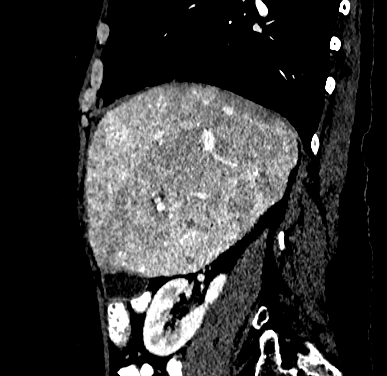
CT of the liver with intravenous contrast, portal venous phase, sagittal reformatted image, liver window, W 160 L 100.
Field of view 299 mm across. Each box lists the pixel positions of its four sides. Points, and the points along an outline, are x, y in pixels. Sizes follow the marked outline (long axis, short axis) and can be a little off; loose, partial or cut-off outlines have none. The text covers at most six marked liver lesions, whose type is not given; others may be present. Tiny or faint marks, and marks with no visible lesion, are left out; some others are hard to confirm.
- Findings: This plane shows at least four marked liver lesions. (1) Hypoattenuating mass lesion, in the right liver lobe, posteriorly, at (269, 185). (2) Hypoattenuating focal lesion, 1.3 x 1.0 cm, in the right liver lobe, outline (220, 138) (225, 140) (228, 145) (228, 149) (225, 154) (220, 154) (216, 150) (217, 141). (3) 1.0 x 0.7 cm ovoid hypoattenuating lesion in the liver, outline (184, 217) (189, 217) (194, 221) (195, 224) (193, 227) (187, 227) (184, 221). (4) Hypoattenuating focal lesion, 0.7 cm, in the right liver lobe, outline (188, 256) (192, 257) (193, 259) (191, 263) (188, 263) (185, 260) (185, 257).
- Appearance: Lesion 1 is hypoattenuating to the liver parenchyma by about 20 HU (105 versus 125 HU). It could be a cluster of lesions or two adjacent lesions that have merged.
- Impression: Multiple liver lesions. All are hypoattenuating to the liver.